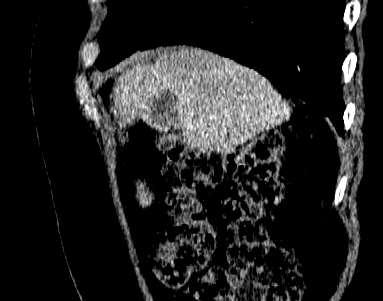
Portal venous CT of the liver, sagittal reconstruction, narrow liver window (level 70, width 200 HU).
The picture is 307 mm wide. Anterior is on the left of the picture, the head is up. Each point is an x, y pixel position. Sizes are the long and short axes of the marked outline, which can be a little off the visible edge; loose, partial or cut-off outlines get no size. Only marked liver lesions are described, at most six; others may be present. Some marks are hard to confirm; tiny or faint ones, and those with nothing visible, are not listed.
- Findings: A poorly enhancing, hypoattenuating mass is seen in the right lobe; it measures about 3.0 x 2.7 cm on this plane.
- Appearance: It measures about 50 HU against about 100 HU in the liver around it.
- Impression: Poorly enhancing, hypoattenuating mass in the right lobe, up to 3.0 cm here.